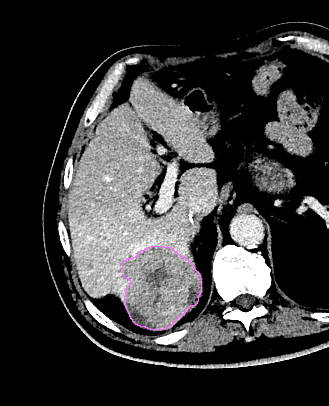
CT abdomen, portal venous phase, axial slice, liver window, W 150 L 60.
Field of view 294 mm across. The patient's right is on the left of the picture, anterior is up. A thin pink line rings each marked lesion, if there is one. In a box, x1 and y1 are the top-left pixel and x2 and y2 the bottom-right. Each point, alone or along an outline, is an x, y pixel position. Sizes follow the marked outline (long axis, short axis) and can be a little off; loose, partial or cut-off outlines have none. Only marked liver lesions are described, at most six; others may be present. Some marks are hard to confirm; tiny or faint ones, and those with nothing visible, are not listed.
On this image: A hypoattenuating lesion is seen in the right lobe, subcapsular; it measures about 74 by 73 mm on this slice. It is hypoattenuating to the liver parenchyma by about 25 HU (75 versus 100 HU).
IMPRESSION: Hypoattenuating lesion in the right lobe, 7.4 cm on this slice.